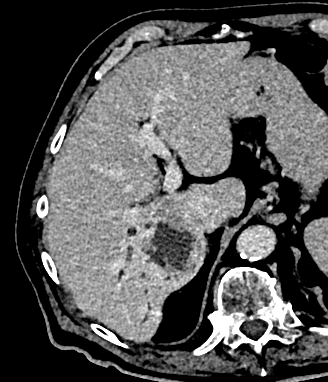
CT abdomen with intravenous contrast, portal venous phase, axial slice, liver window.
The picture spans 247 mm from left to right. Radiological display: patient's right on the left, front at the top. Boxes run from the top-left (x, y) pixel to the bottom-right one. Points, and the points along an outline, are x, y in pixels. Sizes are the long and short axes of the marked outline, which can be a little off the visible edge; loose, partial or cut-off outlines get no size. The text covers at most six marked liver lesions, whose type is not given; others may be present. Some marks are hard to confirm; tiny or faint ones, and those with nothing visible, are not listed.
Lobulated hypoattenuating mass lesion mainly in the right lobe. Its attenuation is about 40 HU; the adjacent liver is about 110 HU. It is partially enhancing, ranging from about 15 to 105 HU. It could be a cluster of lesions or two adjacent lesions that have merged. Location on the image: (173, 245).